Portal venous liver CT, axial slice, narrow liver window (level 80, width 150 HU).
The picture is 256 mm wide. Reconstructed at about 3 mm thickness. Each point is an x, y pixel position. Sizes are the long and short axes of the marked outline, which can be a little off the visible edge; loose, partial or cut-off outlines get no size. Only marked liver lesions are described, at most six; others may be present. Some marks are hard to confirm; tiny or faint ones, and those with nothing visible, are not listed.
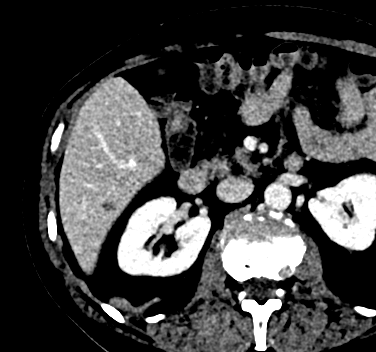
Findings: This slice shows a poorly enhancing, hypoattenuating lesion in the right lobe, about 10 x 8 mm. It measures about 60 HU against about 100 HU in the liver around it. It lies at (108, 206).
Summary: Poorly enhancing, hypoattenuating lesion in the right lobe, 1.0 cm on this slice.